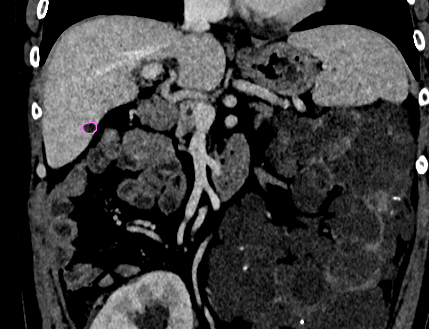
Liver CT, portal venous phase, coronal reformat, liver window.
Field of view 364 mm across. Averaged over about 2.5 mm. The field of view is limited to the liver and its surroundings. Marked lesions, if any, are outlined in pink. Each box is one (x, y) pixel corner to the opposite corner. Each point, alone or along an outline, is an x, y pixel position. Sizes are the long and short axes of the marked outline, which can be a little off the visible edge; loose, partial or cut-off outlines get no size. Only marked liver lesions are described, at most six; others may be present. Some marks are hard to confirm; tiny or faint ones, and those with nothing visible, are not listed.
On this image: Hypoattenuating focal lesion in the right hepatic lobe, subcapsular, about 1.1 x 0.9 cm. It measures about 15 HU against about 110 HU in the liver around it. It is well circumscribed.
IMPRESSION: Hypoattenuating focal lesion, 1.1 cm, in the right hepatic lobe.